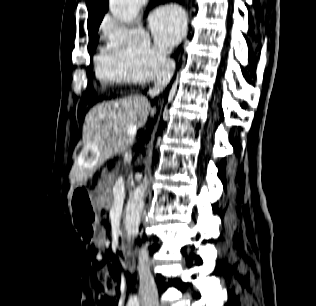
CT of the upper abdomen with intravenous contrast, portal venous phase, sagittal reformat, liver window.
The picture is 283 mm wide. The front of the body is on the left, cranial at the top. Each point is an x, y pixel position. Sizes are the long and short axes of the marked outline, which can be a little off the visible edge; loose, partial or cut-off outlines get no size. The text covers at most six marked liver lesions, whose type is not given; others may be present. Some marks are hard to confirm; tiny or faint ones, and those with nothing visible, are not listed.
This plane shows three marked liver lesions. (1) Almost isoattenuating focal lesion, in the left liver lobe, at (89, 155). (2) Hypoattenuating lesion in the left lobe, at (80, 144). (3) Hyperattenuating lesion, 8 x 6 mm, in the liver, at (132, 128). Lesion 3 is too small to characterize. Lesion 1 measures about 105 HU against about 110 HU in the liver around it.